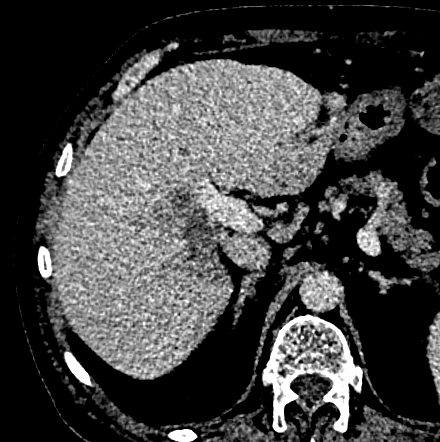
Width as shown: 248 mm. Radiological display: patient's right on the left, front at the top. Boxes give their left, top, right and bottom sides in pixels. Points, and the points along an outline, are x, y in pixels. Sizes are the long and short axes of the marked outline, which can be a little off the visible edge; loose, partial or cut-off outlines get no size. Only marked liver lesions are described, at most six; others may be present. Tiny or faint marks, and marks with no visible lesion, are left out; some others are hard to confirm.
Liver CT, axial slice, narrow liver window (level 80, width 160 HU).
This slice shows at least two marked areas that join into one lesion outside it. (1a) Large lobulated hypoattenuating part mainly in the right lobe, at (181, 214). (1b) Heterogeneous part, in the left lobe, subcapsular, at (286, 177). Part 1a is hypoattenuating to the liver parenchyma by about 30 HU (65 versus 95 HU). Its attenuation is heterogeneous, from about 35 to 95 HU. It may consist of adjoining lesions.